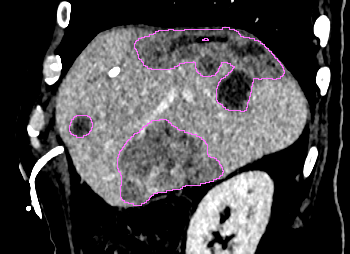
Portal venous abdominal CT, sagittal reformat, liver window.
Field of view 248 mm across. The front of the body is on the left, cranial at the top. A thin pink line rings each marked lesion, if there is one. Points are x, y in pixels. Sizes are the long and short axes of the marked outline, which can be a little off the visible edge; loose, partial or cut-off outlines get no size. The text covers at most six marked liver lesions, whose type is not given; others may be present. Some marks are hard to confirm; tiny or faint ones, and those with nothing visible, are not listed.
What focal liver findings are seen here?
Three focal liver lesions are marked on this plane. (1) Hypoattenuating mass lesion in the right lobe, abutting the liver capsule, 107 by 52 mm overall, at (165, 49). (2) 74 by 59 mm hypoattenuating lesion in the right liver lobe, at (159, 158). (3) Rounded hypoattenuating, poorly enhancing lesion, 16 by 14 mm, in the liver, at (81, 125).
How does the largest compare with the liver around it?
Lesion 1 is hypoattenuating to the liver parenchyma by about 45 HU (60 versus 105 HU). It enhances only in part, measuring from about 20 to 90 HU. It may consist of adjoining lesions.